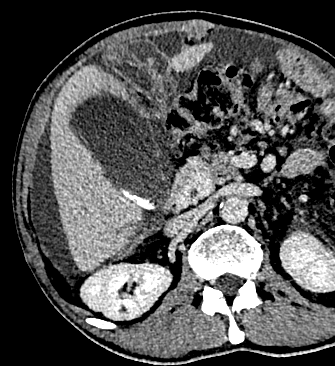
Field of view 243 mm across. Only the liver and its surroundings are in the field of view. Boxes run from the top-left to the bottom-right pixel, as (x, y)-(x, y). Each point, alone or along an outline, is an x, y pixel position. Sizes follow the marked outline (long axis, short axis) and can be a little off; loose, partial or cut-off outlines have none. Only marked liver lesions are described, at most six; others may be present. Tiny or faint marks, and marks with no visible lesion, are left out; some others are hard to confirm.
CT abdomen, axial image, narrow liver window (level 50, width 150 HU).
On this image: A hypoattenuating focal lesion is seen in the right liver lobe. Its attenuation is about 30 HU; the adjacent liver is about 65 HU. Location on the image: (138, 233).
IMPRESSION: Hypoattenuating focal lesion in the right liver lobe.